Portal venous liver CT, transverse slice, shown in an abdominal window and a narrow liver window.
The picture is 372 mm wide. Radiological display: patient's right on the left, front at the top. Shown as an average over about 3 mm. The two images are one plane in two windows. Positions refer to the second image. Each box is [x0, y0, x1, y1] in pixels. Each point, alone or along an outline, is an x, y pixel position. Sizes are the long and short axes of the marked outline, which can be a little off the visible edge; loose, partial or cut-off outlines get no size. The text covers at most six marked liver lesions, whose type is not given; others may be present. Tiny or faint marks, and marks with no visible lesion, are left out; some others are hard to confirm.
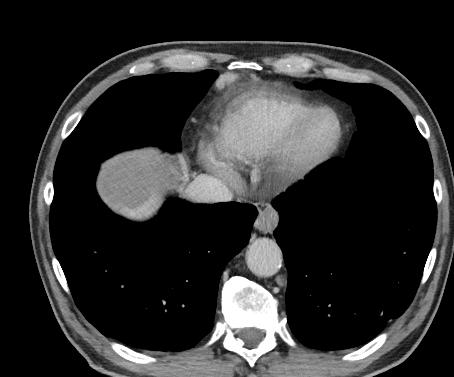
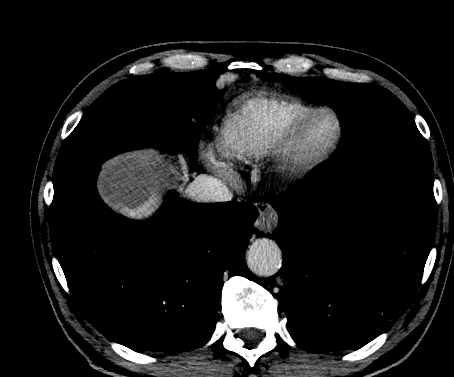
Large poorly enhancing, hypoattenuating lesion mainly in the right lobe, abutting the liver capsule. It is hypoattenuating to the liver parenchyma by about 50 HU (60 versus 110 HU). Position: (133, 182).